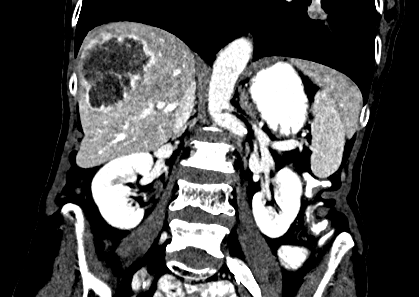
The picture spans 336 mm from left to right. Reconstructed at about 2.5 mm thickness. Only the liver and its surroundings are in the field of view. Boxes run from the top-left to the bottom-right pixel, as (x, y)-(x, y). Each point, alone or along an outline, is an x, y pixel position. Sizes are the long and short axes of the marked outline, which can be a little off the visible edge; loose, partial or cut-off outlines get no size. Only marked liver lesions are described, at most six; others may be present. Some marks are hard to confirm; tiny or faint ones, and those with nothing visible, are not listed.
CT of the upper abdomen, coronal reformatted image, liver window, W 200 L 110.
Description: There is an oval hypoattenuating lesion in the right liver lobe, measuring about 64 x 45 mm. Its attenuation is about 55 HU; the adjacent liver is about 130 HU. Its attenuation is heterogeneous, from about 35 to 90 HU. It is well circumscribed. It lies within (82, 37)-(148, 106).
Conclusion: Oval hypoattenuating lesion, 6.4 cm, in the right liver lobe.